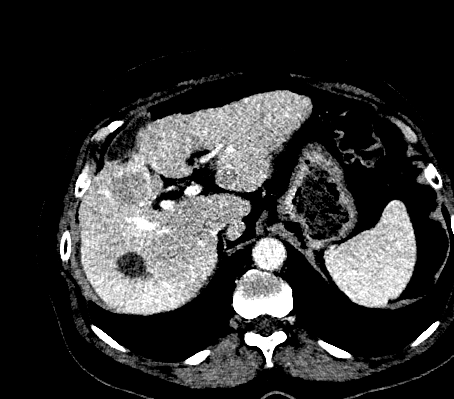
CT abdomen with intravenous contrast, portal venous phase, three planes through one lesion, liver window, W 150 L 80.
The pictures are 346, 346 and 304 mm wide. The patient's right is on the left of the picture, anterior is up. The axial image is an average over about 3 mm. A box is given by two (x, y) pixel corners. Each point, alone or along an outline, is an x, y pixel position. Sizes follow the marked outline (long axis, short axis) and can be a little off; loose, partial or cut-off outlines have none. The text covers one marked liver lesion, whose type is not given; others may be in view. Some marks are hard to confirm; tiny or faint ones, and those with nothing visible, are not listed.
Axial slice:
A rounded hypoattenuating lesion is seen in the right lobe; it measures about 28 x 26 mm on this slice. It measures about 90 HU against about 110 HU in the liver around it. Its outline runs through (130, 173) (139, 173) (142, 175) (145, 180) (144, 194) (135, 204) (124, 205) (115, 200) (111, 192) (111, 186) (113, 179).
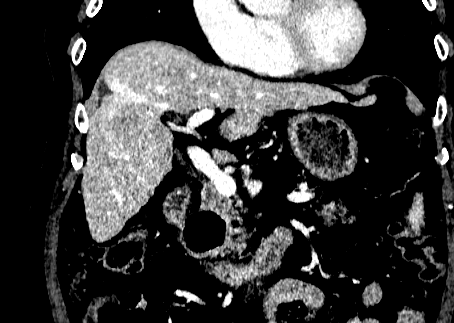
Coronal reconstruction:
29 x 25 mm. Outline: (129, 104) (135, 104) (140, 106) (144, 116) (144, 126) (142, 132) (132, 141) (127, 141) (126, 139) (119, 136) (112, 129) (111, 126) (112, 119) (118, 112) (118, 110) (122, 106).
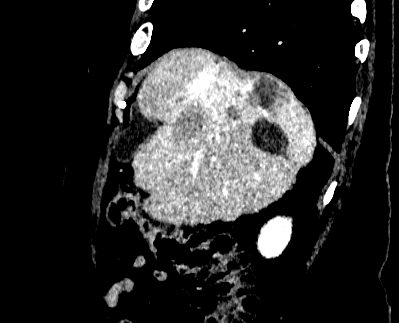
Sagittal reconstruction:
33 x 21 mm. Outline: (191, 104) (198, 104) (203, 110) (206, 116) (205, 124) (201, 132) (196, 134) (195, 136) (182, 139) (181, 141) (176, 141) (173, 137) (173, 129) (176, 119) (185, 106).
Impression: The lesion spans 27 mm transverse, 27 mm anteroposterior and 31 mm craniocaudal, volume about 10 mL.